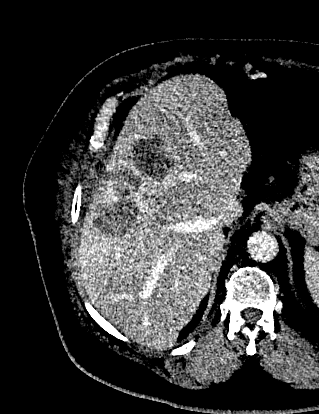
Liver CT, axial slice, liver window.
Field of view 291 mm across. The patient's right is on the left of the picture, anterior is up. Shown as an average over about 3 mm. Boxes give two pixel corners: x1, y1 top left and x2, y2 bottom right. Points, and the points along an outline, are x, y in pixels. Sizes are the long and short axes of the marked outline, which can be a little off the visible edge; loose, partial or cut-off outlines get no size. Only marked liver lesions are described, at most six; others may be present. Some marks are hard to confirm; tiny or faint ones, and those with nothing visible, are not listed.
Findings: This slice shows two marked areas that join into one lesion outside it. (1a) Large hypoattenuating part in the right hepatic lobe, at (116, 219). (1b) 42 x 35 mm hypoattenuating part mostly in the right hepatic lobe, outline 154,135 158,136 163,141 164,150 172,163 168,172 161,178 154,178 144,174 141,174 136,169 131,158 132,146 134,142 139,139 145,139. Part 1a measures about 45 HU against about 80 HU in the liver around it. It may consist of adjoining lesions.